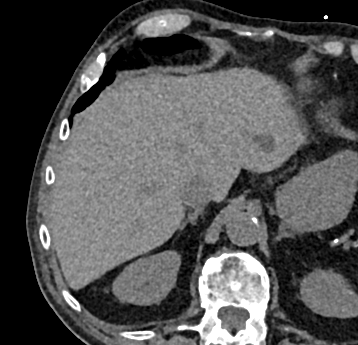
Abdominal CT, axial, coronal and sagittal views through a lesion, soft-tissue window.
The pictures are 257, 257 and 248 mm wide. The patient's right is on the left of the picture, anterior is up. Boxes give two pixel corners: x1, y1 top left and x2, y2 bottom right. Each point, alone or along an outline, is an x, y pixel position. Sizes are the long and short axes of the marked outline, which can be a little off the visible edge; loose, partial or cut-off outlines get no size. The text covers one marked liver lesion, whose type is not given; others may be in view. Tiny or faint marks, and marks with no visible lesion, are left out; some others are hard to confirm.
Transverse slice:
An ovoid hypoattenuating focal lesion is seen in the left hepatic lobe; it measures about 18 x 13 mm on this slice. It is hypoattenuating to the liver parenchyma by about 45 HU (15 versus 60 HU). Its outline runs through 262,134 268,134 273,137 275,143 273,150 260,150 252,141 252,137 254,135.
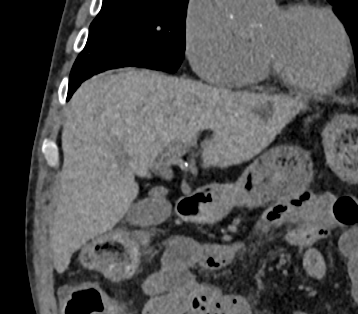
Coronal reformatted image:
17 x 14 mm. Its outline runs through 264,100 270,100 274,104 274,112 272,116 267,120 260,119 252,112 255,104 263,102.
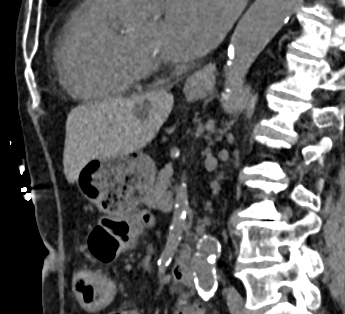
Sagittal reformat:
16 x 13 mm. Its outline runs through 144,99 149,100 151,103 151,109 148,119 140,120 135,116 134,106 135,103 140,102.
Summary: The lesion has a longest axial diameter of 18 mm over all slices, spans 16 mm from top to bottom and holds about 1.7 mL.